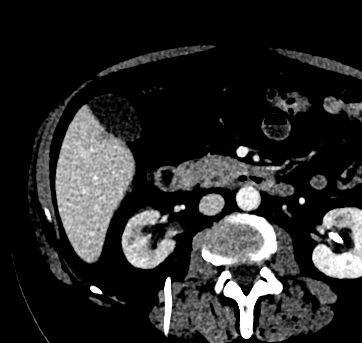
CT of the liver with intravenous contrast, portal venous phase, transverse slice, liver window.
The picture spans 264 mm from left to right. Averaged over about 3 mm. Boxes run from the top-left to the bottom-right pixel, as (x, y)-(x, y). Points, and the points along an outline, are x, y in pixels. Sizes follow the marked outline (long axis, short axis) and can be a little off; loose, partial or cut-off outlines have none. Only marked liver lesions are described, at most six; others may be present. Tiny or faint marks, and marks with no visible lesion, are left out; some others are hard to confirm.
Description: A hypoattenuating lesion is seen in the right lobe; it measures about 4 mm on this slice. It is too small to characterize. Position: (102, 133)-(106, 137).
IMPRESSION: Hypoattenuating lesion in the right lobe, up to 4 mm here.